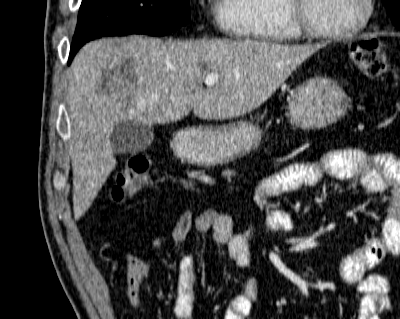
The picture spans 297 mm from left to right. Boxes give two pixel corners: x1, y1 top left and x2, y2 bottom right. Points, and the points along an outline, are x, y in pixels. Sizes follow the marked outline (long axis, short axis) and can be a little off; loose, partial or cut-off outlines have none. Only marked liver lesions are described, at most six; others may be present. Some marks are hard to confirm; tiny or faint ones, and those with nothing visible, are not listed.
CT of the upper abdomen with intravenous contrast, portal venous phase, coronal reformatted image, abdominal window (level 60, width 360 HU).
This plane shows two marked liver lesions. (1) Hypoattenuating lesion, 37 x 31 mm, in the right lobe, outline 120,57 130,57 131,59 133,59 135,72 138,77 132,100 130,104 127,104 126,106 122,106 121,104 118,104 113,100 109,100 104,96 99,96 96,92 97,81 103,69 114,63. (2) 10 x 8 mm hypoattenuating focal lesion in the liver, outline 200,61 206,61 208,63 209,70 207,72 202,72 200,70 198,66 198,63. Lesion 1 measures about 50 HU against about 85 HU in the liver around it. It is partially enhancing, ranging from about 10 to 80 HU.